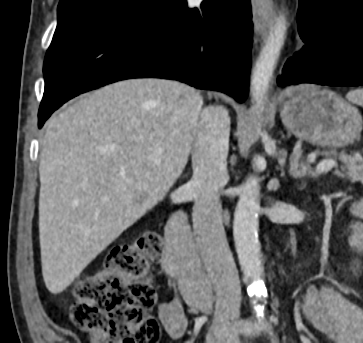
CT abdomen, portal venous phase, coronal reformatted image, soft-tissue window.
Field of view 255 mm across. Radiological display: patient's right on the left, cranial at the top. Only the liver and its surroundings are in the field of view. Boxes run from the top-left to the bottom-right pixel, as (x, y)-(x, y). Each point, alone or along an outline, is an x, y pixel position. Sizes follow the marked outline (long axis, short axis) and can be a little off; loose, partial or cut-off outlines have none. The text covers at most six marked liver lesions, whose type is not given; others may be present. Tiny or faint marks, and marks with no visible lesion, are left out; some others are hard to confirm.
Description: Two marked liver lesions are seen on this plane. (1) Hypoattenuating lesion, 1.2 x 1.0 cm, in the right hepatic lobe, within (132, 191)-(148, 204). (2) Hypoattenuating lesion, in the right hepatic lobe, at (181, 96). Lesion 1 is hypoattenuating to the liver parenchyma by about 30 HU (75 versus 105 HU).
Conclusion: Multiple liver lesions in the right lobe, up to 1.2 cm here.